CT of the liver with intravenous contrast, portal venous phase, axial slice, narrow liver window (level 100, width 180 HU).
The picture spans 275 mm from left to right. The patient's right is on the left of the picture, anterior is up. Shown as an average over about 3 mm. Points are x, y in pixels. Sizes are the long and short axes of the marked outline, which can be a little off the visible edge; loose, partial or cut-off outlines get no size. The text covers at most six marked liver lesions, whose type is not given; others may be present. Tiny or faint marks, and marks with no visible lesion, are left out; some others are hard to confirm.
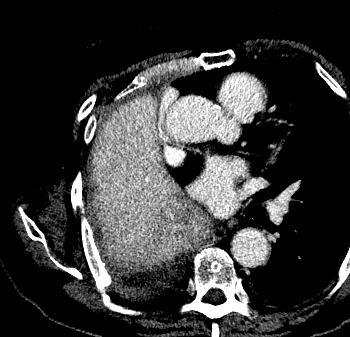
Hypoattenuating lesion in the liver. It is hypoattenuating to the liver parenchyma by about 25 HU (85 versus 110 HU). It lies at (186, 203).